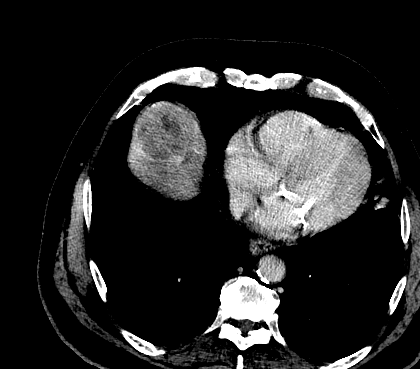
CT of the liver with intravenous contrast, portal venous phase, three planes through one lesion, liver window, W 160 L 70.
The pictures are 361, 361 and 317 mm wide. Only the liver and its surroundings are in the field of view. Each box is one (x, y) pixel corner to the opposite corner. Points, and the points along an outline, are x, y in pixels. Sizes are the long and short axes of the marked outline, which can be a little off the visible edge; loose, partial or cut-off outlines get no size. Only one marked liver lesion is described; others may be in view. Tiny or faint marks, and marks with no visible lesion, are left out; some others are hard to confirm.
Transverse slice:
There is a mass with heterogeneous enhancement in the liver, measuring about 5.4 x 4.6 cm. Position: (138, 107) to (195, 159).
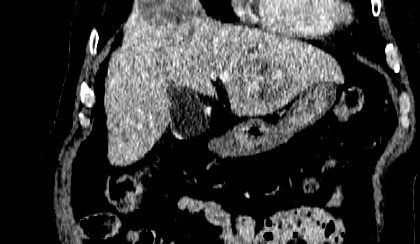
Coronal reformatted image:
Location on the image: (158, 13).
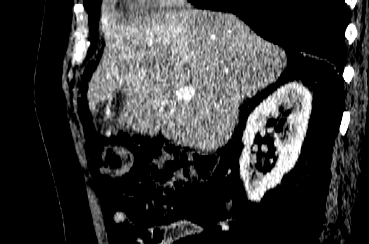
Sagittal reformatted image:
It lies at (137, 13).
Summary: Mass with heterogeneous enhancement in the liver.